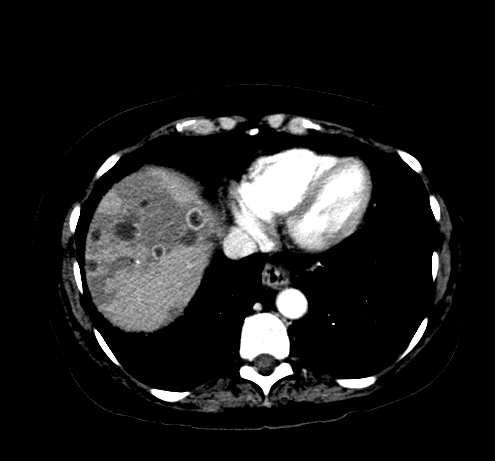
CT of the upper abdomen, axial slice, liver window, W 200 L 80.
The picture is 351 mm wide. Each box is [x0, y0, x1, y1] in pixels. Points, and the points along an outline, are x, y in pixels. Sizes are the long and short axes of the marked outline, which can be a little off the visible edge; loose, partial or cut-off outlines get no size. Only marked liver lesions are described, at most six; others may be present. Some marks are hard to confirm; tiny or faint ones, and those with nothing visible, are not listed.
Description: This slice shows eight marked areas, which belong to seven liver lesions. (1a) Hypoattenuating part in the right hepatic lobe, at (126, 230). It is larger on the slices below. (2) Hypoattenuating focal lesion, 13 by 10 mm, in the right lobe, outline 188,230 193,230 197,233 197,239 191,245 186,245 180,240. (3) Hypoattenuating focal lesion in the right lobe, at (124, 263). (4) Round hypoattenuating lesion, 10 by 10 mm, in the liver, outline 193,212 198,213 202,218 202,221 199,225 193,225 189,220 189,216. (1b) Hypoattenuating part in the right liver lobe, at (93, 265). It is larger on the slices below. (5) 7 mm hypoattenuating lesion in the right hepatic lobe, within [91, 231, 100, 240]. At this size, lesion 5 is too small to characterize. Part 1a measures about 20 HU against about 75 HU in the liver around it.
Summary: Multiple liver lesions. All are hypoattenuating to the liver.